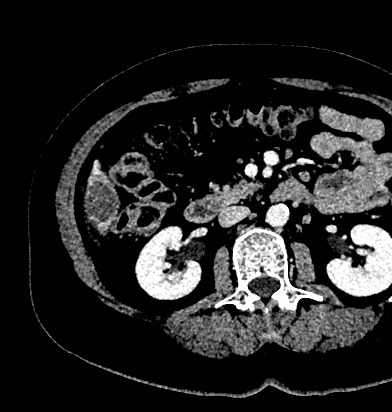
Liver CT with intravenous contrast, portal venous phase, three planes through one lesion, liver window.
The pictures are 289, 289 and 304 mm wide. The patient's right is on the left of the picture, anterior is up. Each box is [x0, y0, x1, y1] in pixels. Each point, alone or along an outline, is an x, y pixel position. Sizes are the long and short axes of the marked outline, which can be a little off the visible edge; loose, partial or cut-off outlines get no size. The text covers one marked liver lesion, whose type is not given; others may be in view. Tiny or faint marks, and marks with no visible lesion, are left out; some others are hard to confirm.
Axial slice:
Rounded mass lesion in the right lobe, about 30 x 26 mm. Its outline runs through 98,182 107,185 113,191 118,201 118,207 115,214 104,221 95,220 89,217 84,206 84,199 88,188 92,184.
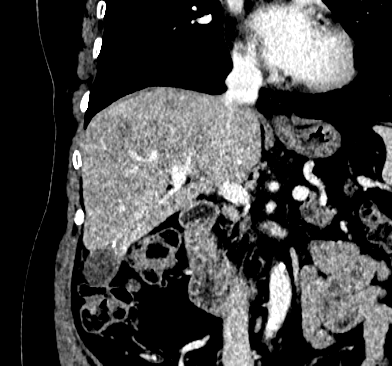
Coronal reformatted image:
31 x 24 mm. Its edge follows 98,248 112,249 118,259 118,266 113,277 109,281 103,283 102,285 92,285 87,281 83,270 86,261.
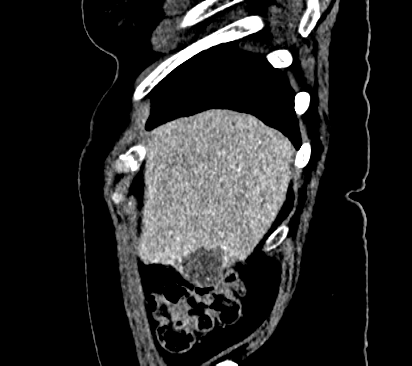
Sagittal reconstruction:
32 x 28 mm. Outline: 199,248 218,248 222,253 222,262 220,265 219,275 214,282 208,283 207,285 200,285 199,283 191,281 187,277 183,269 182,264 185,257.
Summary: The lesion is 2.7 x 3.0 x 2.9 cm in extent (transverse x anteroposterior x craniocaudal), about 11 mL.